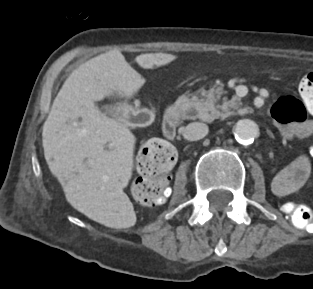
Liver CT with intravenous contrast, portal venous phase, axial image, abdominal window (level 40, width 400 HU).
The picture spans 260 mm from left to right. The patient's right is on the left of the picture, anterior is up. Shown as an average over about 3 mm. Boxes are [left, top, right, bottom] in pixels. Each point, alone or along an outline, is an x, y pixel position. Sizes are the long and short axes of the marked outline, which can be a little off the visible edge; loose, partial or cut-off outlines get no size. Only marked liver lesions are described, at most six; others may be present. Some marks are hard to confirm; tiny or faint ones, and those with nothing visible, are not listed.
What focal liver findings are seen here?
A hypoattenuating lesion is seen in the right liver lobe; it measures about 4 mm on this slice. At this size it is too small to characterize.
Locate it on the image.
Outline: 51,157 53,157 54,159 52,161 50,160.